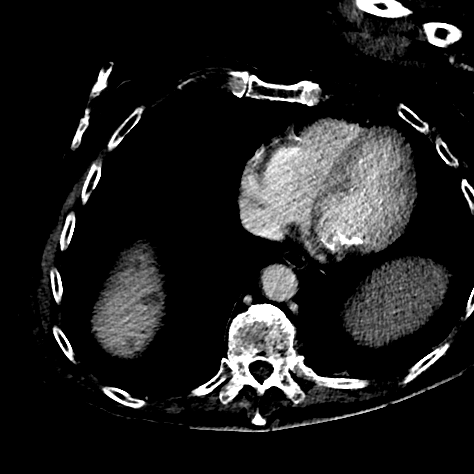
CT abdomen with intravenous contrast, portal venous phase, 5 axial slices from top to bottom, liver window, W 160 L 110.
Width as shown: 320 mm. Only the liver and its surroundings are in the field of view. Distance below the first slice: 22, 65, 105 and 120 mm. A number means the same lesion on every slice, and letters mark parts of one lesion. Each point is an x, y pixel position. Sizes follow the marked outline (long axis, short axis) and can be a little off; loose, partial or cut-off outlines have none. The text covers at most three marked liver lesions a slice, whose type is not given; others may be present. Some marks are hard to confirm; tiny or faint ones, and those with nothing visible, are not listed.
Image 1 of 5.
(1) Hypoattenuating lesion in the right liver lobe, about 10 x 8 mm. It measures about 70 HU against about 100 HU in the liver around it. Position: (150, 299).
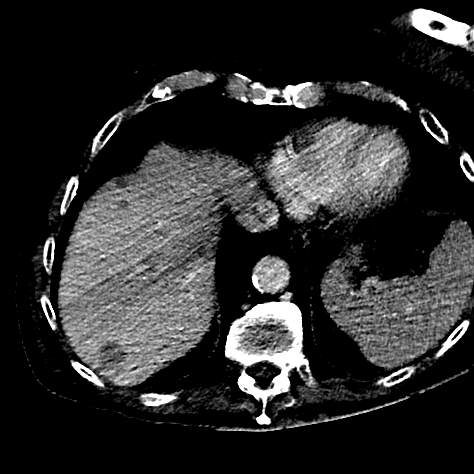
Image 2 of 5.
Two marked liver lesions are seen on this slice. (2) Rounded hypoattenuating lesion, 20 x 17 mm, in the right liver lobe, posteriorly, at (111, 354). (3) 6 mm hypoattenuating lesion in the right liver lobe, at (123, 204). Lesion 3 is too small to characterize. Lesion 2's attenuation is about 85 HU; the adjacent liver is about 120 HU.
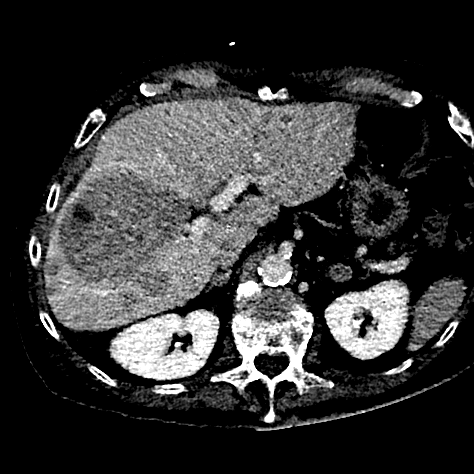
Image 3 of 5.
(4) Hypoattenuating mass in the right liver lobe, about 91 x 87 mm overall. Its attenuation is about 95 HU; the adjacent liver is about 125 HU. It could be a cluster of lesions or two adjacent lesions that have merged.
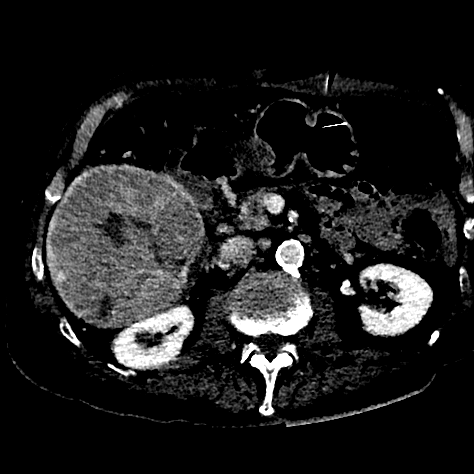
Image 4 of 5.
(4) This slice shows a rounded mass lesion mostly in the right hepatic lobe, abutting the liver capsule, about 114 x 104 mm.
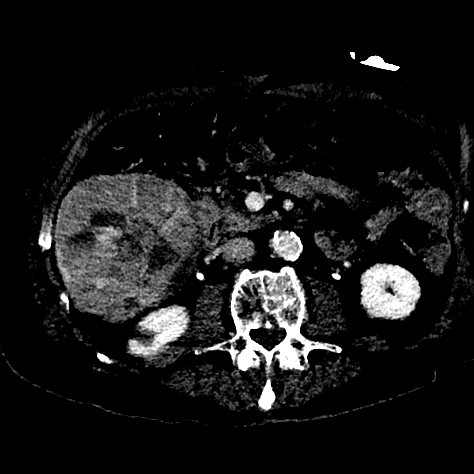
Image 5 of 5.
(4) Round lesion mostly in the right hepatic lobe, about 107 x 91 mm. It shows heterogeneous contrast enhancement, from about 40 to 115 HU.
Impression: These slices show four marked liver lesions in the right lobe. The largest has a longest axial diameter of 114 mm over all slices, spans 130 mm from top to bottom and holds about 620 mL.